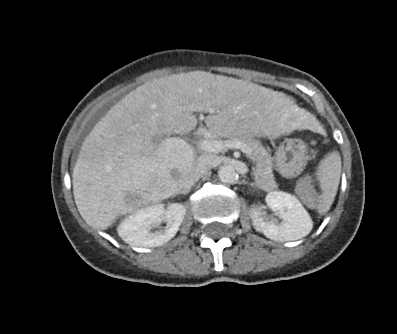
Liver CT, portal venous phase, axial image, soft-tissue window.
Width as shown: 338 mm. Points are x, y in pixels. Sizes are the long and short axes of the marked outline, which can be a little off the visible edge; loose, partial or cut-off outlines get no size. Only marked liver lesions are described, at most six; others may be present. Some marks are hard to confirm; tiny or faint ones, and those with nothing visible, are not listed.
Two focal liver lesions are marked on this slice. (1) 18 x 14 mm hypoattenuating lesion in the right liver lobe, at (132, 199). (2) 11 x 10 mm round hypoattenuating lesion in the liver, at (175, 174). Lesion 1 is hypoattenuating to the liver parenchyma by about 40 HU (75 versus 115 HU).